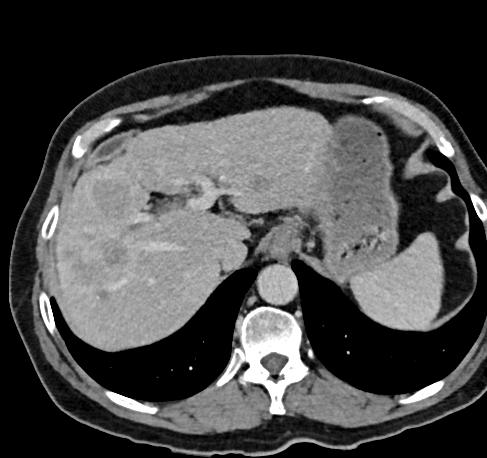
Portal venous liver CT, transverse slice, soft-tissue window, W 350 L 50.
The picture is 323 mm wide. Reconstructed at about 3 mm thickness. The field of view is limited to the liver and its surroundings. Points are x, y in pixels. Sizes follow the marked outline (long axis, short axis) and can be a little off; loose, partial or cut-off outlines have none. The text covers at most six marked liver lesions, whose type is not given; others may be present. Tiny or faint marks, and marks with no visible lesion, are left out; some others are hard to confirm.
There are six marked areas on this slice; they are parts of five liver lesions. (1) 29 x 25 mm rounded hypoattenuating lesion in the right hepatic lobe, at (113, 198). (2) Hypoattenuating focal lesion, 18 x 17 mm, in the right lobe, at (114, 253). (3) Round hypoattenuating lesion, 13 x 11 mm, in the left liver lobe, at (259, 184). (4a) Hypoattenuating part in the right hepatic lobe, at (79, 266). This slice passes near its lower end. (4b) Hypoattenuating part in the right lobe, toward the back, at (103, 294). It is larger on the slices above. (5) Hypoattenuating lesion, 6 mm, in the right lobe, at (68, 253). At this size, lesion 5 is too small to characterize. Lesion 1's attenuation is about 80 HU; the adjacent liver is about 100 HU.